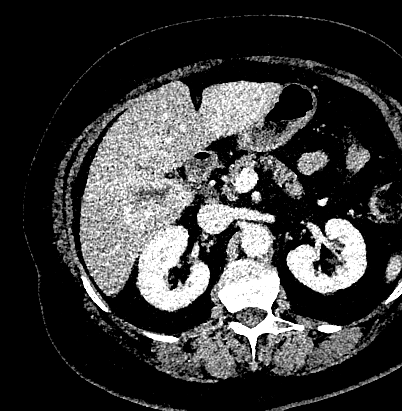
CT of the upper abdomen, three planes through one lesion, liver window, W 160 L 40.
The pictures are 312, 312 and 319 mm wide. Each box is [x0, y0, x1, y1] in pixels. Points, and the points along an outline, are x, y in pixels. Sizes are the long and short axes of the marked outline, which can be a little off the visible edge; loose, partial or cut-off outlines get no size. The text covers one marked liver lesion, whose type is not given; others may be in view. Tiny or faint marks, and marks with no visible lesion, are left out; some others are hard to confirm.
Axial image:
A hypoattenuating lesion is seen in the right hepatic lobe; it measures about 25 x 11 mm on this slice. It is hypoattenuating to the liver parenchyma by about 55 HU (25 versus 80 HU). Position: [138, 187, 168, 201].
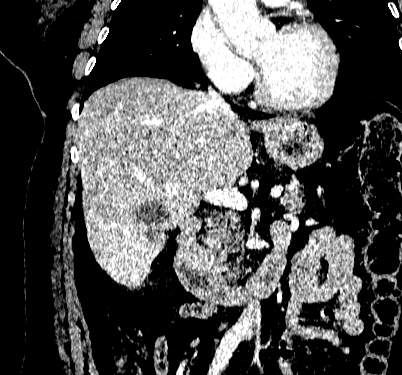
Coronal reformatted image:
31 x 21 mm overall. Its bounding box is [138, 201, 169, 240].
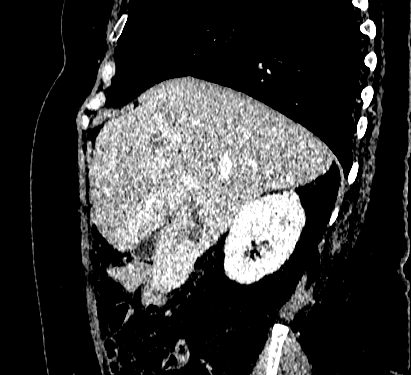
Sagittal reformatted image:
31 x 11 mm. Its bounding box is [188, 201, 201, 240].
Conclusion: The lesion is 2.6 x 1.2 x 3.1 cm in extent (transverse x anteroposterior x craniocaudal), about 3.5 mL.